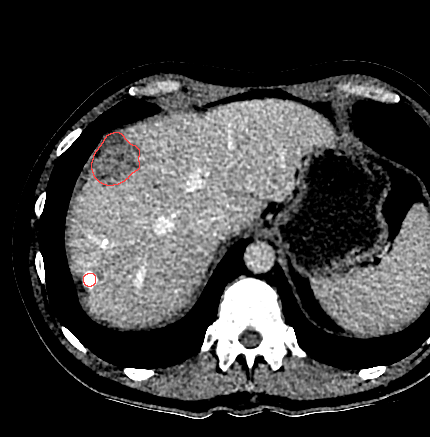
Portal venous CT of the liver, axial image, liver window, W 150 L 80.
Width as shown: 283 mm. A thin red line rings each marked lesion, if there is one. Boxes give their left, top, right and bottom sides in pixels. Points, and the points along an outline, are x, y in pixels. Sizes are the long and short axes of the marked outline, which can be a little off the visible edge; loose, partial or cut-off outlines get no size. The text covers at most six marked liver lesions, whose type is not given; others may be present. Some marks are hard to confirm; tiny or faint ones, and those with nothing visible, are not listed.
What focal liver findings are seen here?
Two focal liver lesions are marked on this slice. (1) 35 by 30 mm hypoattenuating lesion mostly in the right hepatic lobe, subcapsular, at (116, 159). (2) 8 mm markedly hyperattenuating lesion in the right lobe, at (89, 279).
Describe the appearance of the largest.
Lesion 1 measures about 70 HU against about 100 HU in the liver around it.